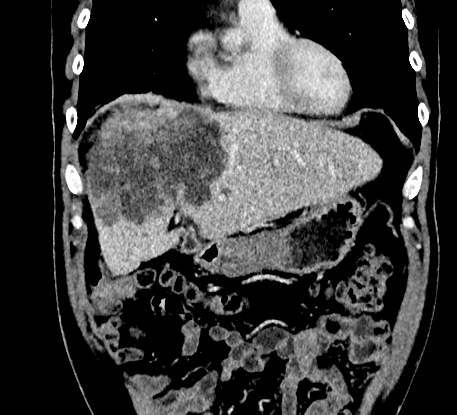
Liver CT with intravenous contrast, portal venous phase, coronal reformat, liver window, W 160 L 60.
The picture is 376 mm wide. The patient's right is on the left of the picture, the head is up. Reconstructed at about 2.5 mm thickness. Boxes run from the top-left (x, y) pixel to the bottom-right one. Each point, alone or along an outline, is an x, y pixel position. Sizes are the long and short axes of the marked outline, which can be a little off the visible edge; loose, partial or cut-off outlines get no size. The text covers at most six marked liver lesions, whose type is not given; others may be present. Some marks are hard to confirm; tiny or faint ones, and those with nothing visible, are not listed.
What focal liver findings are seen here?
There is a large hypoattenuating, poorly enhancing lesion mainly in the right lobe.
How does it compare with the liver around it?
Its attenuation is about 40 HU; the adjacent liver is about 85 HU.
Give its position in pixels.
It lies at (132, 179).